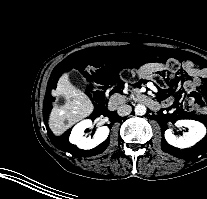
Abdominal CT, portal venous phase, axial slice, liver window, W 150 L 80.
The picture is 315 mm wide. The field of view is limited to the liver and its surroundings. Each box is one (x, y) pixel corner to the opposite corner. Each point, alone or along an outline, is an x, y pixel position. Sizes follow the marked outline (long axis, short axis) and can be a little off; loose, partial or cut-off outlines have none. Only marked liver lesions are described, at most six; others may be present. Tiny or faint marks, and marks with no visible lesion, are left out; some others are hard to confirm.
Two focal liver lesions are marked on this slice. (1) Rounded hypoattenuating, poorly enhancing focal lesion, 18 by 16 mm, in the right hepatic lobe, within (56, 95) to (66, 106). (2) Hypoattenuating lesion, 9 mm, in the right hepatic lobe, within (63, 119) to (68, 124). Lesion 2 is too small to characterize. Lesion 1 measures about 50 HU against about 115 HU in the liver around it.